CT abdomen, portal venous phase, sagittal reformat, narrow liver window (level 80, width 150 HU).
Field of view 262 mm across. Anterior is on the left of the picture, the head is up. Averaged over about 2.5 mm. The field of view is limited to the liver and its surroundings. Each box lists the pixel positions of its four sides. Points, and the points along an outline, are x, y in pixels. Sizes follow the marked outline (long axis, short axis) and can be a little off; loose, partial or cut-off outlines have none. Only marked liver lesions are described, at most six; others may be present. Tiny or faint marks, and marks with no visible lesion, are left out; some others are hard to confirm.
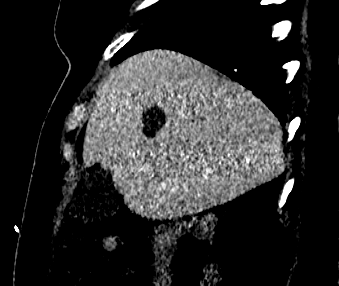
Ovoid hypoattenuating focal lesion in the right hepatic lobe, about 26 x 18 mm. It is hypoattenuating to the liver parenchyma by about 80 HU (5 versus 85 HU). Its margin is well defined. Its outline runs through (153, 106) (158, 107) (164, 112) (165, 121) (162, 126) (155, 132) (153, 137) (146, 137) (143, 132) (143, 112) (149, 107).